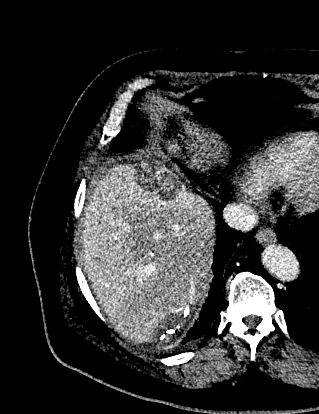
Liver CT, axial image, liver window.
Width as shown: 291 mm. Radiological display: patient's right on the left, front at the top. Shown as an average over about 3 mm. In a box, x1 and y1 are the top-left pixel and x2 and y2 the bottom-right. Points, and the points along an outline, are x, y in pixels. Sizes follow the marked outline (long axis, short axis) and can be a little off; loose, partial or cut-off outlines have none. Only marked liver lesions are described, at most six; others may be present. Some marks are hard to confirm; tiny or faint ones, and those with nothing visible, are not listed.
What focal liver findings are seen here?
Lobulated hypoattenuating mass lesion mostly in the right hepatic lobe.
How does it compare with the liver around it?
It measures about 45 HU against about 80 HU in the liver around it. Its outline is notched, as when neighboring lesions touch.
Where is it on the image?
Location on the image: (149, 173).